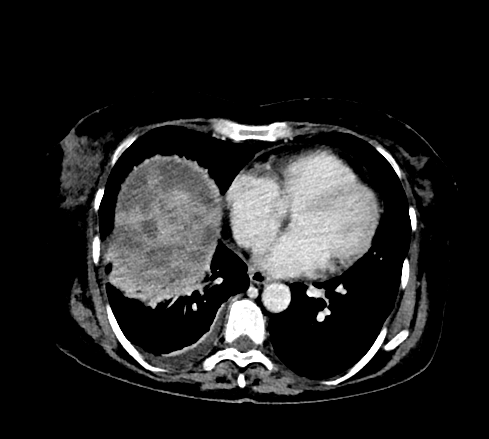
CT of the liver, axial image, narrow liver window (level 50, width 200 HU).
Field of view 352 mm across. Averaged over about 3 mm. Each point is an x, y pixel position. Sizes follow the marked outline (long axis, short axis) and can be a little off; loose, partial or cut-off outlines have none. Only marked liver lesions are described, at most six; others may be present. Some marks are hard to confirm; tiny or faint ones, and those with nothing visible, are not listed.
FINDINGS: This slice shows a large hypoattenuating mass lesion in the liver, subcapsular. It measures about 40 HU against about 65 HU in the liver around it. It could be a cluster of lesions or two adjacent lesions that have merged. Position: (163, 266).
Conclusion: Large hypoattenuating mass lesion in the liver.